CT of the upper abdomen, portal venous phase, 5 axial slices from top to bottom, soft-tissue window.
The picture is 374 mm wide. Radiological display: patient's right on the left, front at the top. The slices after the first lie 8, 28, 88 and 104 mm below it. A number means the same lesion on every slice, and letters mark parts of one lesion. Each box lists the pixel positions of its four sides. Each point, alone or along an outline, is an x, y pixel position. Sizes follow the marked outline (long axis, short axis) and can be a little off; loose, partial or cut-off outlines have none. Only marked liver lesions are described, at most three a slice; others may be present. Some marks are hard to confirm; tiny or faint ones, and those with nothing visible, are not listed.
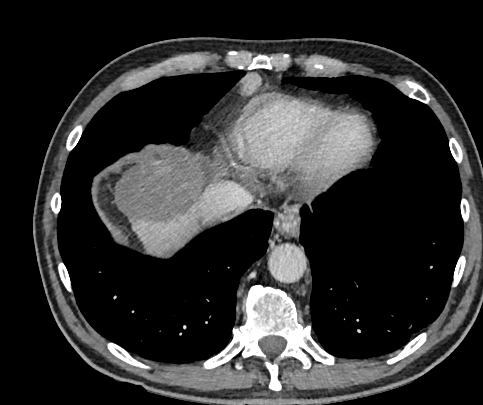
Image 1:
(1) There is a poorly enhancing, hypoattenuating mass lesion mainly in the right lobe, subcapsular, measuring about 70 by 48 mm. It measures about 45 HU against about 100 HU in the liver around it. Position: left=116, top=152, right=201, bottom=221.
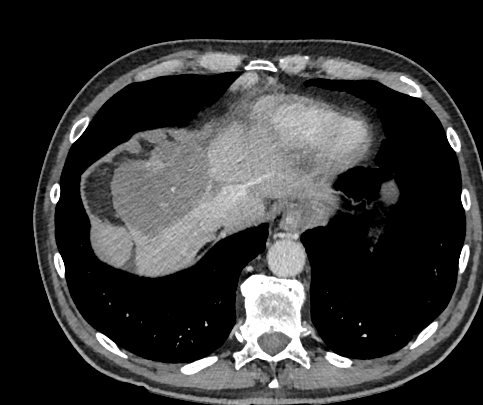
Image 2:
(1) A hypoattenuating, poorly enhancing mass lesion is seen mainly in the right lobe, subcapsular; it measures about 83 by 65 mm on this slice. Its attenuation is about 45 HU; the adjacent liver is about 95 HU. It lies within left=112, top=138, right=208, bottom=236.
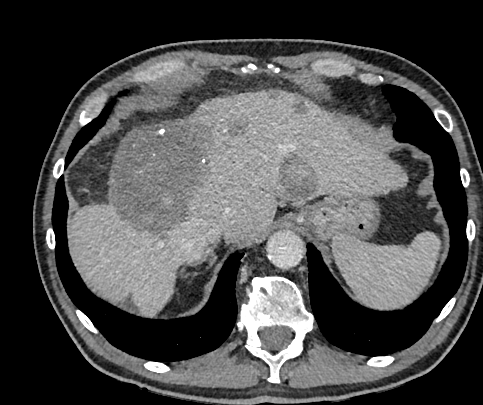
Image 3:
At least five marked liver lesions are seen on this slice. (1) 94 by 68 mm hypoattenuating lesion mostly in the right hepatic lobe, subcapsular, within left=110, top=122, right=203, bottom=235. (2) Hypoattenuating mass lesion, 36 by 28 mm, in the left lobe, within left=279, top=153, right=317, bottom=197. (3) Hypoattenuating, poorly enhancing lesion, 18 by 14 mm, in the left liver lobe, within left=228, top=117, right=248, bottom=136. Lesion 1 is hypoattenuating to the liver parenchyma by about 55 HU (40 versus 95 HU). A markedly hyperattenuating focus of over 500 HU lies within it at (161, 129).
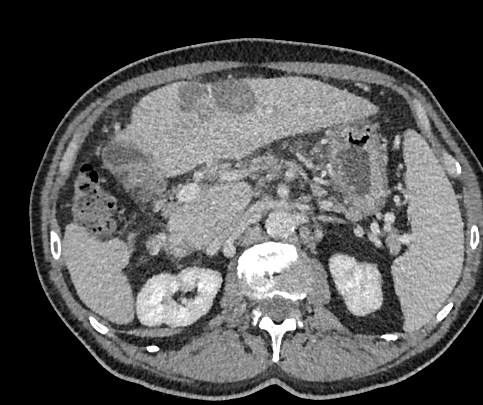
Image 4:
This slice shows at least two marked areas that join into one lesion outside it. (1a) Hypoattenuating, poorly enhancing part, mostly in the left hepatic lobe, abutting the liver capsule, at (234, 95). It is larger on the slices above. (1b) Poorly enhancing, hypoattenuating part in the liver, at (192, 96). It is larger on the slices above. Part 1a's attenuation is about 45 HU; the adjacent liver is about 100 HU. Its margin is well defined.
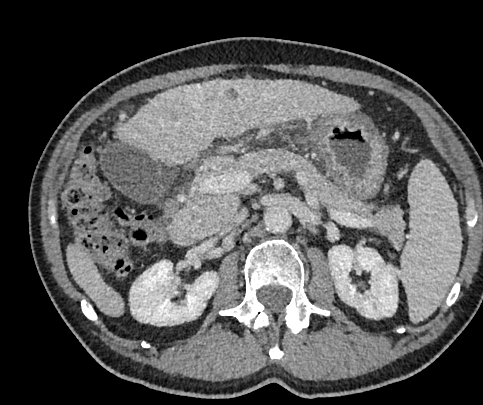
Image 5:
(1) This slice shows a hypoattenuating lesion in the left liver lobe. This slice passes near its lower end. Position: (232, 94).
Impression: Five marked liver lesions are seen on these slices in both lobes. The largest has a longest axial diameter of 112 mm over all slices, spans 118 mm from top to bottom and holds about 330 mL.